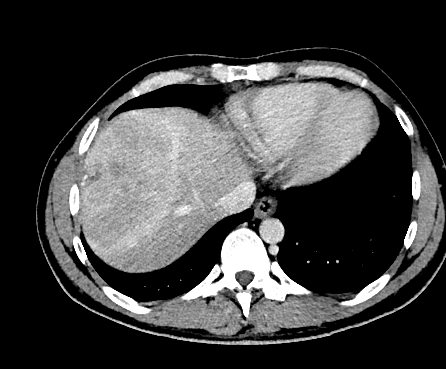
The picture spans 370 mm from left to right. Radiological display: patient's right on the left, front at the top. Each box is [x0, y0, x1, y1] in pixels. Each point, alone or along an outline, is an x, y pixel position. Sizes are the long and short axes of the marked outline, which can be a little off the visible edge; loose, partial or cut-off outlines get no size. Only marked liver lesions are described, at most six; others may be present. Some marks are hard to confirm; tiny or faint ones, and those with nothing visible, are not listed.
Portal venous liver CT, transverse slice, liver window, W 200 L 50.
Findings: There is an almost isoattenuating lesion mainly in the right lobe, measuring about 111 by 73 mm. Its edge follows 145,115 161,115 169,119 174,124 178,133 178,151 175,160 175,165 163,208 154,223 145,231 131,239 118,240 96,231 87,220 86,217 87,167 97,144 103,136 116,127 122,119 127,117 136,118.
Impression: Almost isoattenuating lesion, 11.1 cm, mainly in the right lobe.